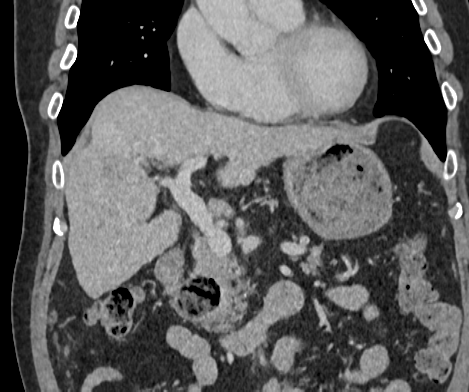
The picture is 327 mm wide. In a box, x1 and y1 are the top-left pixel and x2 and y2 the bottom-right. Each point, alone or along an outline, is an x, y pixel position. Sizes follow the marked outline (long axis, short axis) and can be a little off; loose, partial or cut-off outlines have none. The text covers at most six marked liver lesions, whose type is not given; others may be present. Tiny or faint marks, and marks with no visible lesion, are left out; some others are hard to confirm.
CT of the liver, portal venous phase, coronal reformat, soft-tissue window, W 400 L 40.
Description: Hypoattenuating focal lesion in the right liver lobe, about 2.3 x 2.0 cm. It measures about 75 HU against about 95 HU in the liver around it. Its outline runs through 111,153 120,153 121,155 126,156 130,161 129,173 127,177 118,184 110,183 102,175 103,159.
Impression: Hypoattenuating focal lesion in the right liver lobe, up to 2.3 cm here.